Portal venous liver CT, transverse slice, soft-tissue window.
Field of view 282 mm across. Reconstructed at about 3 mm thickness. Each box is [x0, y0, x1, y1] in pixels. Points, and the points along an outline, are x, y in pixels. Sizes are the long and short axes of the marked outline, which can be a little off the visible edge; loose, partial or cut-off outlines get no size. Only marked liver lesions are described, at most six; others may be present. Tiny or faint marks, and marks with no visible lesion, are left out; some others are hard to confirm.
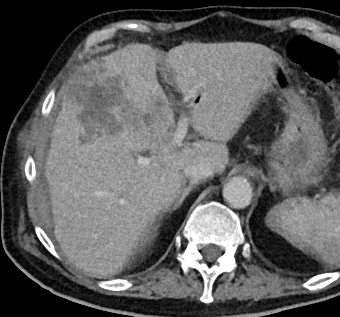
FINDINGS: This slice shows a poorly enhancing, hypoattenuating lesion mostly in the right hepatic lobe, about 91 x 72 mm overall. It is hypoattenuating to the liver parenchyma by about 35 HU (55 versus 90 HU). Its outline is notched, as when neighboring lesions touch. Its edge follows 98,59 104,60 107,75 118,75 122,78 126,95 139,108 144,109 157,97 165,98 169,109 168,119 151,129 124,129 114,135 102,135 82,143 79,140 83,132 78,118 80,107 66,98 64,88 78,69.
Summary: Poorly enhancing, hypoattenuating lesion, 9.1 cm, mostly in the right hepatic lobe.